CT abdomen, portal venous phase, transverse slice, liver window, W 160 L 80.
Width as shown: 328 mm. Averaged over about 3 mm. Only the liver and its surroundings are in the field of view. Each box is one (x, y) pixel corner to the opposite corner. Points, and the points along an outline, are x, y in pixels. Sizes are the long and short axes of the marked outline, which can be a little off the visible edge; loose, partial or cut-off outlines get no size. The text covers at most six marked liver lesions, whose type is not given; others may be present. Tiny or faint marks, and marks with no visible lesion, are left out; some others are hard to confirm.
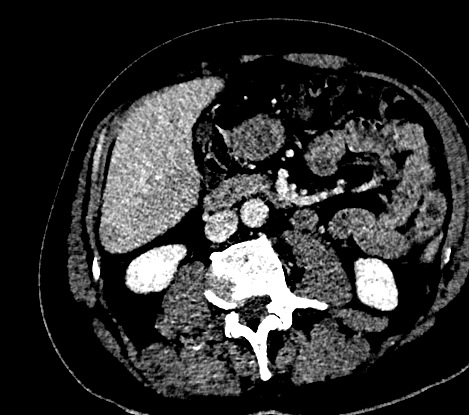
Description: This slice shows a slightly hypoattenuating mass in the liver. It measures about 90 HU against about 100 HU in the liver around it. Position: (173, 192).
IMPRESSION: Slightly hypoattenuating mass in the liver.